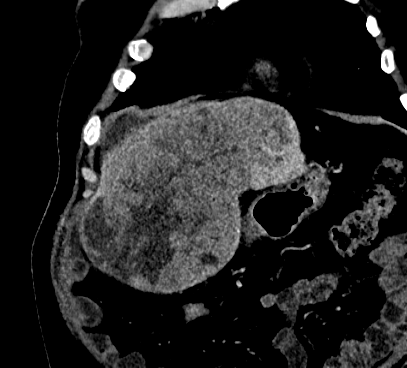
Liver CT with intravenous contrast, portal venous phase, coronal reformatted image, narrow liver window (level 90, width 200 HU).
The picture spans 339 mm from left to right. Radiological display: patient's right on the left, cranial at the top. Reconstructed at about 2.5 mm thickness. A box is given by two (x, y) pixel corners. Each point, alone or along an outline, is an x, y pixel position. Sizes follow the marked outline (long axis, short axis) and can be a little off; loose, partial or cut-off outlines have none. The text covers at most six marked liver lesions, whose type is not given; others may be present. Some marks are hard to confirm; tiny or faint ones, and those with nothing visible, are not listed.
A large lesion is seen in the liver, subcapsular. It is partially enhancing, ranging from about 20 to 90 HU. Location on the image: (167, 218).